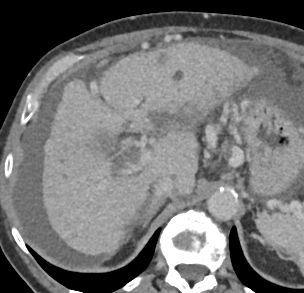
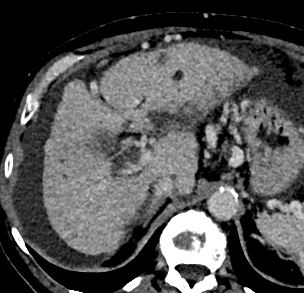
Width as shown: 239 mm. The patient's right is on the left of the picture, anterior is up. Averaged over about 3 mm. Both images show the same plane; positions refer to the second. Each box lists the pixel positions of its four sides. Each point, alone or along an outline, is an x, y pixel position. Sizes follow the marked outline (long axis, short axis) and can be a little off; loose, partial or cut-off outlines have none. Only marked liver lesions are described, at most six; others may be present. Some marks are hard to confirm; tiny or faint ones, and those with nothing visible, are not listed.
CT of the liver with intravenous contrast, portal venous phase, transverse slice, shown in an abdominal window and a narrow liver window.
FINDINGS: Three focal liver lesions are marked on this slice. (1) Poorly enhancing, hypoattenuating lesion, in the left liver lobe, at (187, 114). This slice passes near its lower end. (2) 9 by 7 mm hypoattenuating focal lesion in the left liver lobe, within left=173, top=71, right=182, bottom=80. (3) Hypoattenuating focal lesion, in the left liver lobe, at (162, 58). This slice passes near its lower end. Lesion 2 is too small to characterize. Lesion 1's attenuation is about 45 HU; the adjacent liver is about 85 HU.
IMPRESSION: Three liver lesions in the left lobe on this slice. All are hypoattenuating to the liver.